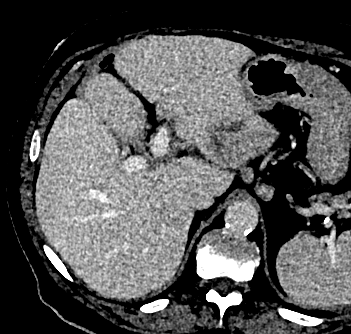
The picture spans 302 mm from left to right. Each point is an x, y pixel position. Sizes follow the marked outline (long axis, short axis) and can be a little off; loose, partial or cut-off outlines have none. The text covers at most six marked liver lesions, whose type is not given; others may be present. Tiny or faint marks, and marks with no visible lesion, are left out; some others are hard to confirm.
Abdominal CT, transverse slice, liver window.
There is a slightly hypoattenuating lesion in the left hepatic lobe, measuring about 5.9 x 3.7 cm. Its attenuation is about 85 HU; the adjacent liver is about 100 HU.